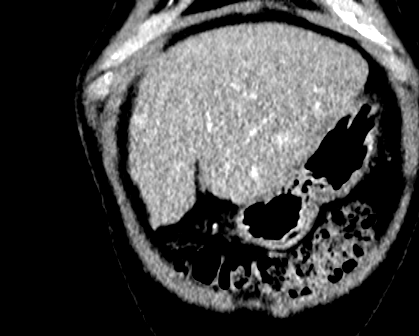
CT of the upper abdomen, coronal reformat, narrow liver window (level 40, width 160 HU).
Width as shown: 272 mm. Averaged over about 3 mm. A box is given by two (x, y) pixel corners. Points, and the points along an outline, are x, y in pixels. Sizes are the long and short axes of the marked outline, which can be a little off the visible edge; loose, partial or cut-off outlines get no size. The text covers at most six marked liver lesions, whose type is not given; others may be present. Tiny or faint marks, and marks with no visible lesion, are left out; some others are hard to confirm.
- Findings: Hyperattenuating lesion in the liver, subcapsular, about 12 x 10 mm.
- Appearance: It measures about 95 HU against about 70 HU in the liver around it.
- Position: (131, 113)-(147, 125).
- Impression: Hyperattenuating lesion in the liver, up to 1.2 cm here.